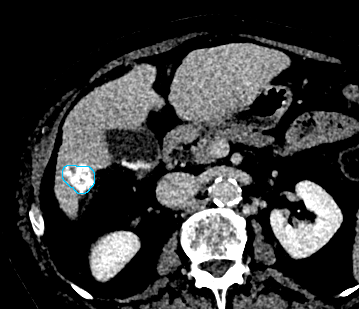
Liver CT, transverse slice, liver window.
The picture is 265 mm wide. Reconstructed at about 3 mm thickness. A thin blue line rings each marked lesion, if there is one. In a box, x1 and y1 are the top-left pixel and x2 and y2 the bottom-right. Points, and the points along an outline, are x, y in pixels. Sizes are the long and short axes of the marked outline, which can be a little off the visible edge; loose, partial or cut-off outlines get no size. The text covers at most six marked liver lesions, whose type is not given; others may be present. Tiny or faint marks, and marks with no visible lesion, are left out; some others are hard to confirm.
Description: Hyperattenuating lesion in the right hepatic lobe, about 24 by 20 mm. Its attenuation is about 165 HU; the adjacent liver is about 95 HU. It is heterogeneous.
Conclusion: Hyperattenuating lesion, 2.4 cm, in the right hepatic lobe.